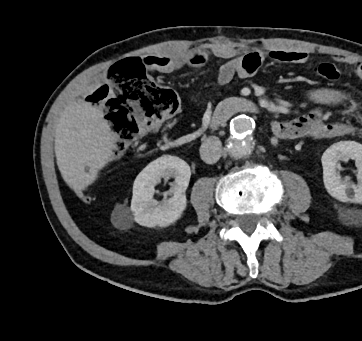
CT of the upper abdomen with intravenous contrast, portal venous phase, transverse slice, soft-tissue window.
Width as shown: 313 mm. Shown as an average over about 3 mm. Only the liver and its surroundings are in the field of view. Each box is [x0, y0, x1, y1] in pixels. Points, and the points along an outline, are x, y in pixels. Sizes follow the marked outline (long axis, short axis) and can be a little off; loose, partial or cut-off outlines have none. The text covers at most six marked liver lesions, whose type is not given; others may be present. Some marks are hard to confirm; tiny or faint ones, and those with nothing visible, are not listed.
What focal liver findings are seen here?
A hypoattenuating lesion is seen in the right liver lobe; it measures about 7 mm on this slice. It is too small to characterize.
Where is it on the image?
Its edge follows 85,166 88,166 90,168 89,172 85,172 84,170.